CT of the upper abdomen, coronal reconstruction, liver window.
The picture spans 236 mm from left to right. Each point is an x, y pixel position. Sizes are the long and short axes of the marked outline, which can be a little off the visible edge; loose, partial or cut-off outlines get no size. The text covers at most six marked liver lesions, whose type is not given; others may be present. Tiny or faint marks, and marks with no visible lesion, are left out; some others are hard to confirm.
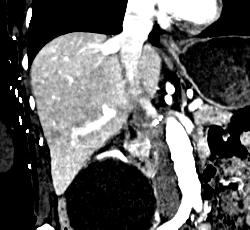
Description: This plane shows a hypoattenuating lesion in the right liver lobe, about 8 by 6 mm. At this size it is too small to characterize. It lies at (54, 135).
IMPRESSION: Hypoattenuating lesion in the right liver lobe, up to 8 mm here.